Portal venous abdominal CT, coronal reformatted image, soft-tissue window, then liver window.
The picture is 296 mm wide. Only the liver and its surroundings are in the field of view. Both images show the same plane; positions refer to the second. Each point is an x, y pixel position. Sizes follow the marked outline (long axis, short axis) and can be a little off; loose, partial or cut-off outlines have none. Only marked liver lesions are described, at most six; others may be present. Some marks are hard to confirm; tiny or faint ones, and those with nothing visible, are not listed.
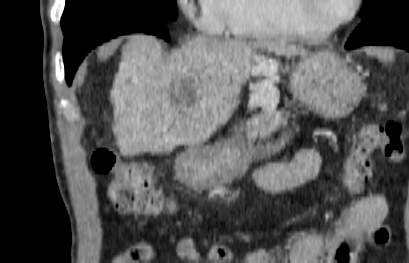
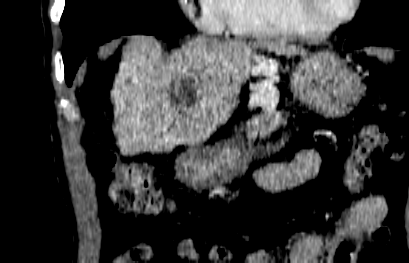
- Findings: Hypoattenuating lesion in the liver.
- Appearance: It measures about 50 HU against about 95 HU in the liver around it. It is partially enhancing, ranging from about 25 to 85 HU.
- Position: (183, 91).
- Impression: Hypoattenuating lesion in the liver.